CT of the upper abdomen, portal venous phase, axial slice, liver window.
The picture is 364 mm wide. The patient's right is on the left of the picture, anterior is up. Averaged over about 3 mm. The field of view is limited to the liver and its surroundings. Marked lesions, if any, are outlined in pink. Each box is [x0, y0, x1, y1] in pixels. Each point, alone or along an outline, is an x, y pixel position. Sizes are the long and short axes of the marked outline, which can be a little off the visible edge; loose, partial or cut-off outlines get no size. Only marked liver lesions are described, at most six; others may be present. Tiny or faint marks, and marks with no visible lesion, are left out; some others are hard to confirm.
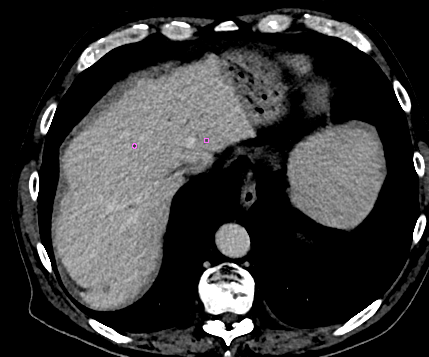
This slice shows two marked liver lesions. (1) 0.3 cm hypoattenuating lesion in the left lobe, at (206, 140). (2) 0.3 cm hypoattenuating focal lesion in the liver, at (134, 145). At this size, both are too small to characterize.